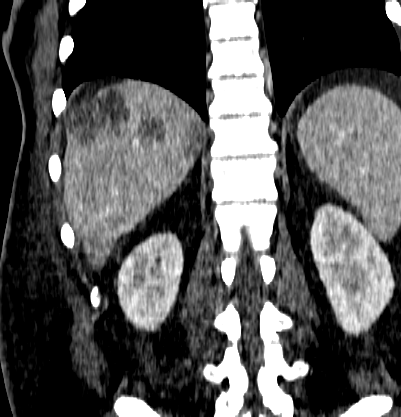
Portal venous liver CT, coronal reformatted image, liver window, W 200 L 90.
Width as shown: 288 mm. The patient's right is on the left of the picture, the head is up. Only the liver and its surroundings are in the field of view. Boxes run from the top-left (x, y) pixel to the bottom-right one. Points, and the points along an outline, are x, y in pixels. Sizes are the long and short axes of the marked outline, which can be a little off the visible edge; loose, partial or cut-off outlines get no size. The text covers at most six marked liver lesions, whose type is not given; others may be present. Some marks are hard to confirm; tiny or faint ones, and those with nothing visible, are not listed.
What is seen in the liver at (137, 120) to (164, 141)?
Hypoattenuating lesion in the right hepatic lobe, about 20 x 16 mm. It measures about 60 HU against about 100 HU in the liver around it.
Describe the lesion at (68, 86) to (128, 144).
Hypoattenuating lesion in the right lobe, about 48 x 41 mm. It is hypoattenuating to the liver parenchyma by about 50 HU (50 versus 100 HU). It is partially enhancing, ranging from about 20 to 80 HU.
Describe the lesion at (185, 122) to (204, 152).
Oval hypoattenuating lesion in the liver, about 23 x 15 mm. It is hypoattenuating to the liver parenchyma by about 30 HU (70 versus 100 HU).